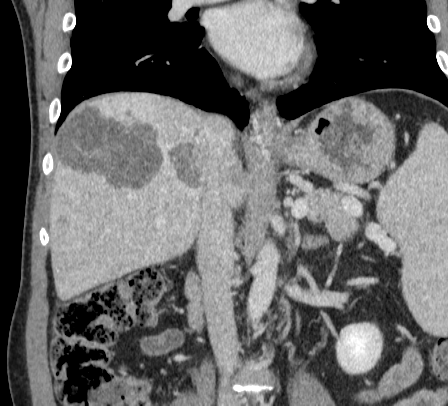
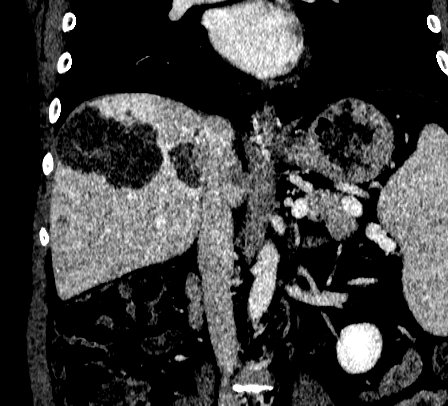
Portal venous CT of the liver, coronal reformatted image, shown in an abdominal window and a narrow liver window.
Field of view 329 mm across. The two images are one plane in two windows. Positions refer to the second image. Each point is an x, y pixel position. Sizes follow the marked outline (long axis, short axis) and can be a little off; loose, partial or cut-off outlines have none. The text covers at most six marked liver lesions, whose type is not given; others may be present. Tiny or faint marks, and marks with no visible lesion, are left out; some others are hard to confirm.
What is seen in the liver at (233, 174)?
Hypoattenuating lesion in the liver. It is hypoattenuating to the liver parenchyma by about 25 HU (80 versus 105 HU).
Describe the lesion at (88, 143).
Hypoattenuating lesion in the right lobe, about 7.8 x 5.0 cm. Its attenuation is about 30 HU; the adjacent liver is about 120 HU. Its margin is well defined.
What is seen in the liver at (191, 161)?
Hypoattenuating mass lesion in the liver. Its attenuation is about 60 HU; the adjacent liver is about 120 HU. It enhances only in part, measuring from about 35 to 110 HU. Its margin is well defined.